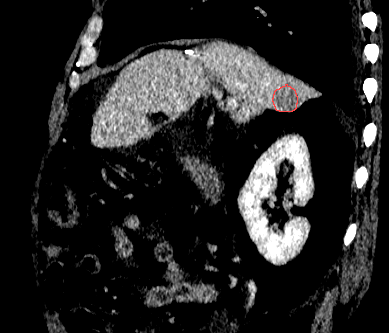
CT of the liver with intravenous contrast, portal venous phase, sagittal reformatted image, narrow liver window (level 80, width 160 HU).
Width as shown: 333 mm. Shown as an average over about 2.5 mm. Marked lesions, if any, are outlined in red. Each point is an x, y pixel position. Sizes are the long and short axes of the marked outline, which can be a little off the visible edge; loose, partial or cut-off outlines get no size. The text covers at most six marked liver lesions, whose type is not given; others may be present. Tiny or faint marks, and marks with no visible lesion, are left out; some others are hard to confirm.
- Findings: There is a rounded hypoattenuating lesion in the liver, subcapsular, measuring about 2.2 x 2.2 cm.
- Appearance: It is hypoattenuating to the liver parenchyma by about 25 HU (75 versus 100 HU).
- Impression: Rounded hypoattenuating lesion, 2.2 cm, in the liver.